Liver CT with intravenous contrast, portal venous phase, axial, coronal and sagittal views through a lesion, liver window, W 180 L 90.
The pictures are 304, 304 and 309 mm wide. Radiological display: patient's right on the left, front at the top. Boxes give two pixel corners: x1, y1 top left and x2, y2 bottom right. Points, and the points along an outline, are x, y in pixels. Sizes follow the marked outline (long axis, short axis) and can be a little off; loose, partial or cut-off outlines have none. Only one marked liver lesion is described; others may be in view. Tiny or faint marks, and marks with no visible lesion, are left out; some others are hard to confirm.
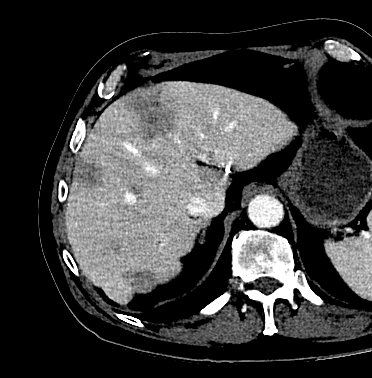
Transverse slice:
There is a hypoattenuating lesion in the right lobe, toward the back. It measures about 80 HU against about 115 HU in the liver around it. Position: (136, 278).
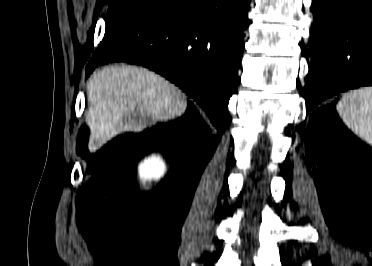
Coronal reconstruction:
2.6 x 1.6 cm. Position: x1=123 y1=110 x2=154 y2=128.
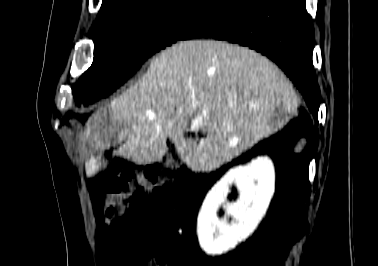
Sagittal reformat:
1.8 x 1.2 cm. Position: x1=270 y1=107 x2=287 y2=128.
Conclusion: Hypoattenuating lesion in the right lobe.